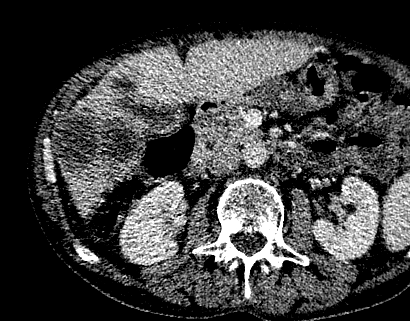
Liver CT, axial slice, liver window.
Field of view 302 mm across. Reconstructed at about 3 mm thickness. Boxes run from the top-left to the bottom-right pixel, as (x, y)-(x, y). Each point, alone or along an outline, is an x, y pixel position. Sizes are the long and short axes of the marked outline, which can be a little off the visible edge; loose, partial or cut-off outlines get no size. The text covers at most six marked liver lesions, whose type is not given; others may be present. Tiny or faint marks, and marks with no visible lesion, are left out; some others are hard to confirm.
FINDINGS: Two marked liver lesions are seen on this slice. (1) Large hypoattenuating lesion in the right liver lobe, at (78, 139). It is larger on the slices above. (2) Hypoattenuating focal lesion, in the right hepatic lobe, anteriorly, at (125, 85). Lesion 1's attenuation is about 35 HU; the adjacent liver is about 75 HU.
Impression: Multiple liver lesions in the right lobe.